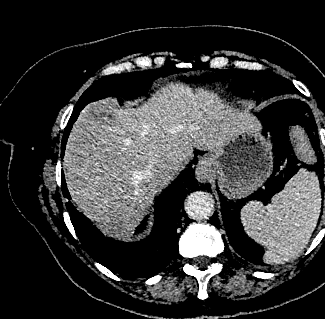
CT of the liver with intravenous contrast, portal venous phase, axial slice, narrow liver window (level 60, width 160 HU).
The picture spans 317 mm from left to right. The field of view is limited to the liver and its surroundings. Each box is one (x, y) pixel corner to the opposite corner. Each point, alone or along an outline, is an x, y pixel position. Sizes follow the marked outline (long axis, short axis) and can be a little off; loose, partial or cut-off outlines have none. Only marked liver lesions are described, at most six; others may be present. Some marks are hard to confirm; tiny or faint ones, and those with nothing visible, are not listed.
Description: There is a hypoattenuating lesion mostly in the right hepatic lobe. It measures about 55 HU against about 75 HU in the liver around it. Location on the image: (104, 113).
Conclusion: Hypoattenuating lesion mostly in the right hepatic lobe on this slice.